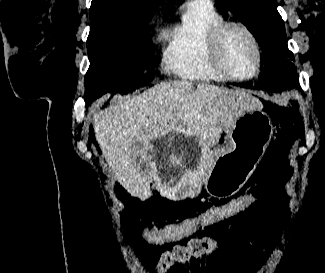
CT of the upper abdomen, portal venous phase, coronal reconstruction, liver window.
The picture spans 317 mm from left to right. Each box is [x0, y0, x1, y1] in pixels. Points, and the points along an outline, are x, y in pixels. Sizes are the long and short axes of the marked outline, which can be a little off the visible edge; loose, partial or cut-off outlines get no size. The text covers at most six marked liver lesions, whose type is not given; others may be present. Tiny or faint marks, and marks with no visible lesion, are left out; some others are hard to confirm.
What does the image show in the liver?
One marked liver lesion appears as two separate parts on this plane. (1a) 7.2 x 5.4 cm hypoattenuating, poorly enhancing part mostly in the left hepatic lobe, within [129, 131, 201, 186]. (1b) Hypoattenuating part, in the left lobe, at (183, 191).
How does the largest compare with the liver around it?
Part 1a measures about 35 HU against about 80 HU in the liver around it.